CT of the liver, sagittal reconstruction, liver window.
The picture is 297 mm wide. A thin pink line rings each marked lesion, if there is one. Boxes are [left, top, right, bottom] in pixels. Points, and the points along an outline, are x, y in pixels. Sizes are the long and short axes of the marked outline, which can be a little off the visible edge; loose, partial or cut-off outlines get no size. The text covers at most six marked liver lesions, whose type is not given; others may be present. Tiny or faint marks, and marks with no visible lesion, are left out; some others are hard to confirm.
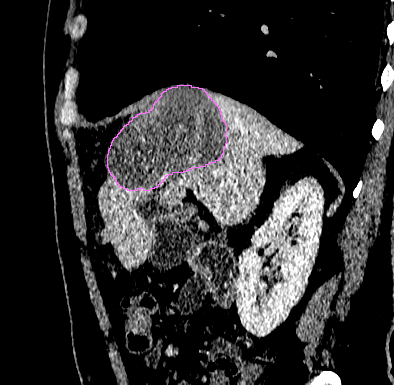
Description: A hypoattenuating mass lesion is seen mostly in the right hepatic lobe, subcapsular; it measures about 95 by 64 mm on this plane. It is hypoattenuating to the liver parenchyma by about 35 HU (40 versus 75 HU).
Conclusion: Hypoattenuating mass lesion mostly in the right hepatic lobe, 9.5 cm on this plane.